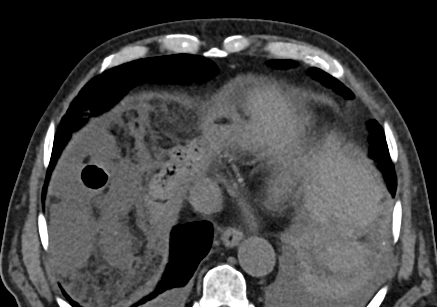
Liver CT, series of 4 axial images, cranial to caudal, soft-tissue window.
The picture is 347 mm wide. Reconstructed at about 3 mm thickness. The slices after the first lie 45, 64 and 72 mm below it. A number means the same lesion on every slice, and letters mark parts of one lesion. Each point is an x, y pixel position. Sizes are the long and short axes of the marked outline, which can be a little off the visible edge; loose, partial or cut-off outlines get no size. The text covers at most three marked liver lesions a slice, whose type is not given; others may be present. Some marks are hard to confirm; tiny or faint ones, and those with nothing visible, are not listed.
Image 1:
No liver lesion is outlined on this slice.
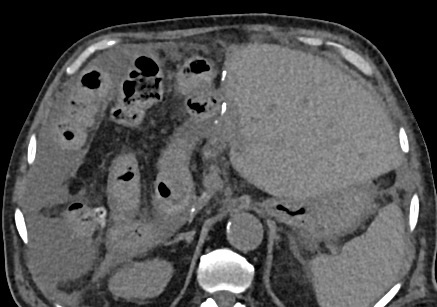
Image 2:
No focal liver lesion is marked on this slice.
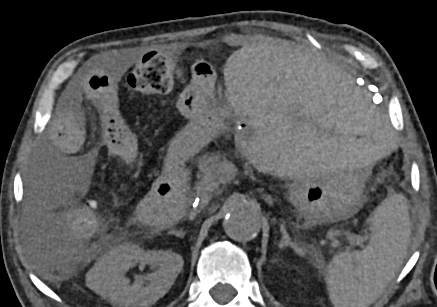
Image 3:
(1) An oval focal lesion is seen in the left liver lobe; it measures about 11 by 7 mm on this slice. Location on the image: (249, 133).
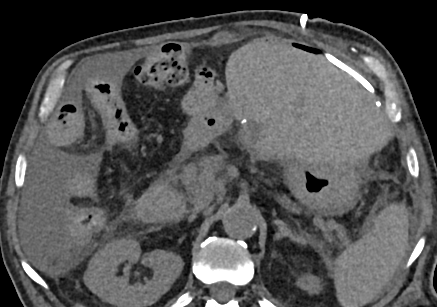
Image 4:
(1) Oval focal lesion in the left liver lobe, about 17 by 12 mm. Position: (252, 130).
Impression: These slices show one marked liver lesion in the left lobe.